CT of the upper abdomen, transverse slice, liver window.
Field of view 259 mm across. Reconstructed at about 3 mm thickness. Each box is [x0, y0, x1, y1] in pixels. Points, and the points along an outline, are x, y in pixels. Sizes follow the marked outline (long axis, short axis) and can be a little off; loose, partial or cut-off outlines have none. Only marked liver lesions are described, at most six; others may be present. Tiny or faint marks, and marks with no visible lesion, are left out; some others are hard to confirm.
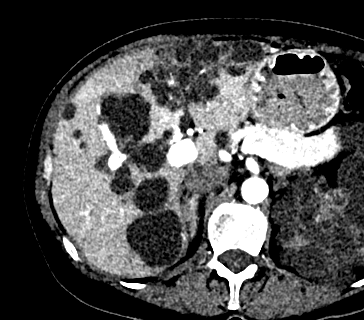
FINDINGS: There are nine marked areas on this slice; they are parts of six liver lesions. (1) Large hypoattenuating mass, mostly in the left hepatic lobe, at (180, 86). (2a) Lobulated hypoattenuating part in the right hepatic lobe, 76 by 42 mm overall, within [110, 172, 184, 267]. (2b) 41 by 35 mm rounded hypoattenuating part mainly in the right lobe, within [101, 93, 149, 145]. (2c) 23 by 16 mm oval hypoattenuating part in the right hepatic lobe, within [132, 146, 161, 170]. (3) Hypoattenuating focal lesion, 14 by 12 mm, in the liver, within [215, 131, 230, 148]. (4) Ovoid hypoattenuating focal lesion, 12 by 9 mm, in the right lobe, anteriorly, within [61, 103, 75, 119]. Lesion 1 is hypoattenuating to the liver parenchyma by about 70 HU (30 versus 100 HU). It is heterogeneous, ranging from about 5 to 70 HU. It could be a cluster of lesions or two adjacent lesions that have merged. It is well circumscribed.
IMPRESSION: Multiple liver lesions in both lobes. All are hypoattenuating to the liver.